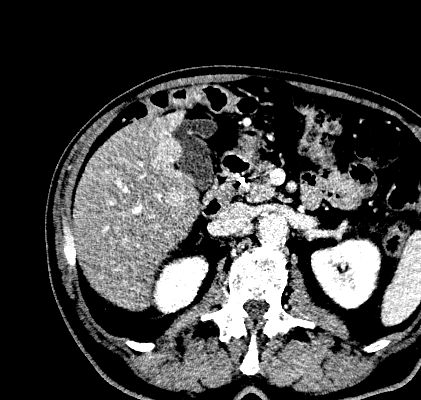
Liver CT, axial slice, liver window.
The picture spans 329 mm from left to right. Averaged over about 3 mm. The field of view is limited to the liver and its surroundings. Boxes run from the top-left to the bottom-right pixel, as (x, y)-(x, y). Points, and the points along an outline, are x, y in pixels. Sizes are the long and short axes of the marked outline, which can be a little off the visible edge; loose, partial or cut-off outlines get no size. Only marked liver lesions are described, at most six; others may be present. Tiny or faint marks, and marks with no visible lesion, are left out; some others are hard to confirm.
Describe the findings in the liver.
A hyperattenuating lesion is seen in the liver.
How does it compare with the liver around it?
It is hyperattenuating to the liver parenchyma by about 20 HU (95 versus 75 HU).
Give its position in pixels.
It lies at (168, 152).